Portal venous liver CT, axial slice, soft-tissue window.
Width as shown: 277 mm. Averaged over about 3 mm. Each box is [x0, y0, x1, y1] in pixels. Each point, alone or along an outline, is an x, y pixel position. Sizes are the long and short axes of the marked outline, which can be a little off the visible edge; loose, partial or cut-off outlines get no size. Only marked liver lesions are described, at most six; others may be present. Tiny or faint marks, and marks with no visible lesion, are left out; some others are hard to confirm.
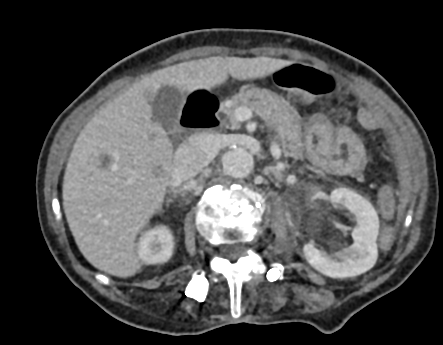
This slice shows at least two marked liver lesions. (1) 10 by 8 mm round hypoattenuating focal lesion in the right liver lobe, within [99, 154, 111, 168]. (2) 8 mm hypoattenuating focal lesion in the right hepatic lobe, within [152, 165, 163, 176]. At this size, lesion 2 is too small to characterize. Lesion 1's attenuation is about 40 HU; the adjacent liver is about 105 HU. Its margin is well defined.